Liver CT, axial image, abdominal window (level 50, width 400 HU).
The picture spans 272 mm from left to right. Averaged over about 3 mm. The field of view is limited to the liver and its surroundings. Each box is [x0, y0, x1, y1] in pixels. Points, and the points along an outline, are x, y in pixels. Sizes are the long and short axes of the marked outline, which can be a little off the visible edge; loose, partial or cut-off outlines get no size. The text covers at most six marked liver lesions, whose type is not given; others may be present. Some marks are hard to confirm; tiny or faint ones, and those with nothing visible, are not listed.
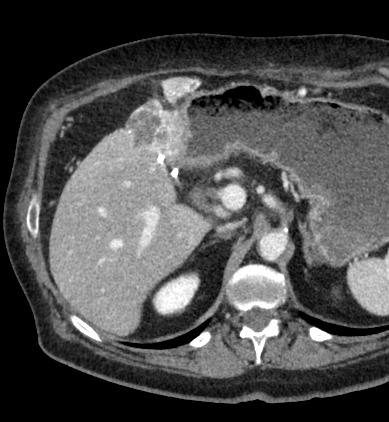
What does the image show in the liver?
Hypoattenuating lesion in the liver, subcapsular, about 30 x 28 mm.
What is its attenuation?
Its attenuation is about 65 HU; the adjacent liver is about 130 HU. It is heterogeneous, ranging from about 40 to 125 HU.
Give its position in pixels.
Its edge follows 149,104 154,105 166,136 161,141 154,140 147,144 138,144 135,142 134,135 129,126 129,120 136,111.